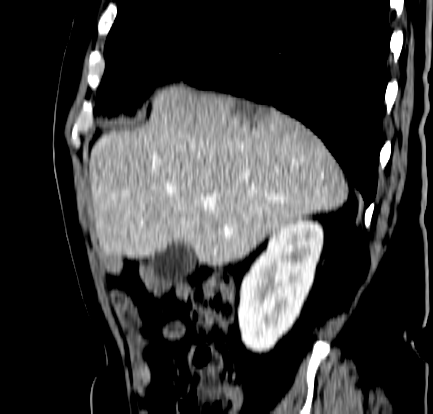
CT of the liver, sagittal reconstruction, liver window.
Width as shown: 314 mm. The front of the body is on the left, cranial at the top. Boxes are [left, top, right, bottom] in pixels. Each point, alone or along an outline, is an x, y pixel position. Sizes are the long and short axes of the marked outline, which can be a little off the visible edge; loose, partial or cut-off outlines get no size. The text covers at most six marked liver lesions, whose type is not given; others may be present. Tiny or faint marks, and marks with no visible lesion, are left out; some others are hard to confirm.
FINDINGS: This plane shows a lobulated hypoattenuating focal lesion in the right hepatic lobe, abutting the liver capsule, about 28 by 18 mm overall. It is hypoattenuating to the liver parenchyma by about 40 HU (45 versus 85 HU). It may consist of adjoining lesions. Position: [231, 100, 269, 130].
Conclusion: Lobulated hypoattenuating focal lesion in the right hepatic lobe, up to 2.8 cm here.